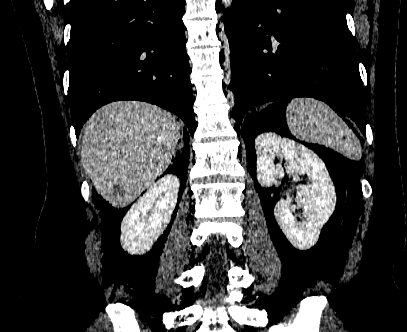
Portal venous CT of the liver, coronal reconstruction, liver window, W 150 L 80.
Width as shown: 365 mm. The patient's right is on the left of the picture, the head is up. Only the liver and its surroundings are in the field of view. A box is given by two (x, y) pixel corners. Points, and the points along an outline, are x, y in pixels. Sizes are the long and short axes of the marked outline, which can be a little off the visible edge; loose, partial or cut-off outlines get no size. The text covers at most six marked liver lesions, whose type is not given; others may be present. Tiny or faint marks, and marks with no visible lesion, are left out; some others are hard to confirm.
Description: This plane shows a rounded poorly enhancing, hypoattenuating lesion in the right lobe, about 11 by 11 mm. Its attenuation is about 55 HU; the adjacent liver is about 90 HU. Its edge follows (116, 183) (118, 183) (119, 185) (121, 185) (123, 187) (123, 192) (120, 194) (114, 194) (112, 192) (113, 186).
IMPRESSION: Rounded poorly enhancing, hypoattenuating lesion in the right lobe, up to 1.1 cm here.